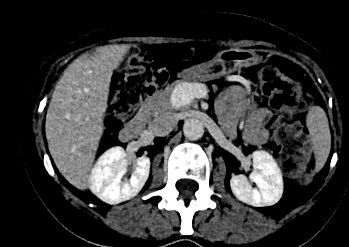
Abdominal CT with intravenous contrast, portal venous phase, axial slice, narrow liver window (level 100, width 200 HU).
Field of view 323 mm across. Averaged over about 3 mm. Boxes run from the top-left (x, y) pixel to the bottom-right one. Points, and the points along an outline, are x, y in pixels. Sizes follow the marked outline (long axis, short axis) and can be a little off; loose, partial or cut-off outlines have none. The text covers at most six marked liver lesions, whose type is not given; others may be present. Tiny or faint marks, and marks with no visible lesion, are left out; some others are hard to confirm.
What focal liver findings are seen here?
This slice shows a hypoattenuating lesion in the right hepatic lobe, toward the front. This slice passes near its lower end.
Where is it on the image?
Position: (91, 51).